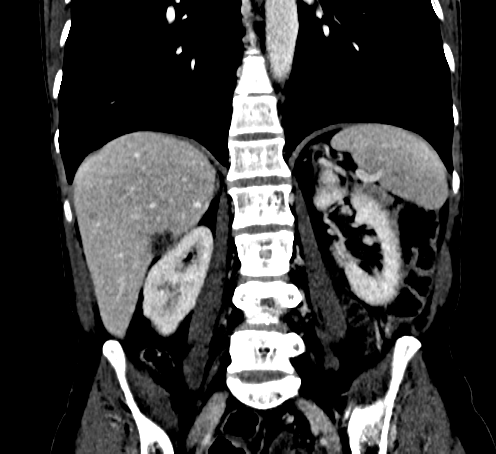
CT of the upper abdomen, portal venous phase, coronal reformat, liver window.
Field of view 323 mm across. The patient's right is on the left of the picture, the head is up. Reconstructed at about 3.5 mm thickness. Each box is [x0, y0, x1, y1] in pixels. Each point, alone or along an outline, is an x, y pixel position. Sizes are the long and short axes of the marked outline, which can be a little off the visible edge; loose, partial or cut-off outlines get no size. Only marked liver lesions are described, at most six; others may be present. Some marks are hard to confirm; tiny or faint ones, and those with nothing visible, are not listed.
Findings: Poorly enhancing, hypoattenuating lesion in the right hepatic lobe. This plane passes near its edge. It measures about 45 HU against about 110 HU in the liver around it. It is well defined. Location on the image: (160, 242).
Impression: Poorly enhancing, hypoattenuating lesion in the right hepatic lobe.